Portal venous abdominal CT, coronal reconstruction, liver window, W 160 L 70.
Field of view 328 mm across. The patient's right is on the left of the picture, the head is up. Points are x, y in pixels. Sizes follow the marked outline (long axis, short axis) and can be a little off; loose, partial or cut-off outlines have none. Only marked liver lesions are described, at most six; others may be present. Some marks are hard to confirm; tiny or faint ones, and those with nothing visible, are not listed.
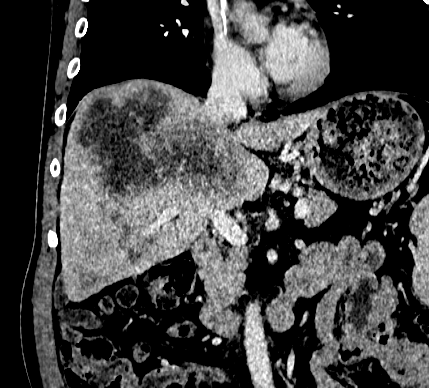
- Findings: This plane shows five marked areas that join into one lesion outside it. (1a) Hypoattenuating part mostly in the right hepatic lobe, 14.0 x 9.2 cm overall, at (137, 147). (1b) Oval hypoattenuating part, 2.4 x 1.5 cm, in the right hepatic lobe, at (142, 247). (1c) Rounded hypoattenuating part, 1.6 x 1.5 cm, in the right liver lobe, at (89, 280). (1d) Hypoattenuating, poorly enhancing part in the right lobe, at (126, 231). (1e) Hypoattenuating part in the right hepatic lobe, at (116, 218).
- Appearance: Part 1a's attenuation is about 40 HU; the adjacent liver is about 90 HU. It enhances only in part, measuring from about 10 to 80 HU. It may consist of adjoining lesions.